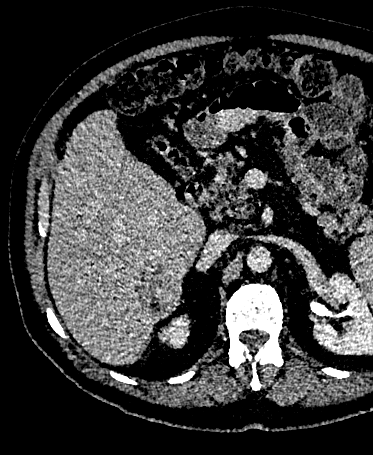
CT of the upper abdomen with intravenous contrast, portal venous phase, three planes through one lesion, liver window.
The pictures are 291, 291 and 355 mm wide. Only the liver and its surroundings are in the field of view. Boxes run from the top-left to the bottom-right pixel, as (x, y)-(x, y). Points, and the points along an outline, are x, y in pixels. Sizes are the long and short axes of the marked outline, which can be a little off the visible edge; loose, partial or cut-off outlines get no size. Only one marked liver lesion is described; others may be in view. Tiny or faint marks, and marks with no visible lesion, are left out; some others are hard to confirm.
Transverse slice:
This slice shows a hypoattenuating lesion in the right hepatic lobe. Its attenuation is about 55 HU; the adjacent liver is about 75 HU. It is partially enhancing, ranging from about 5 to 95 HU. It lies at (156, 292).
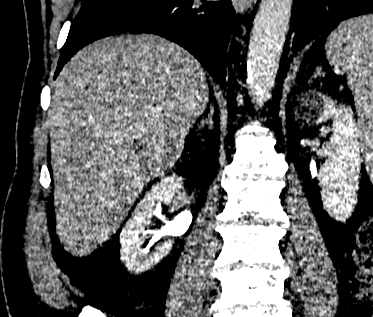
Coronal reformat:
It lies at (156, 153).
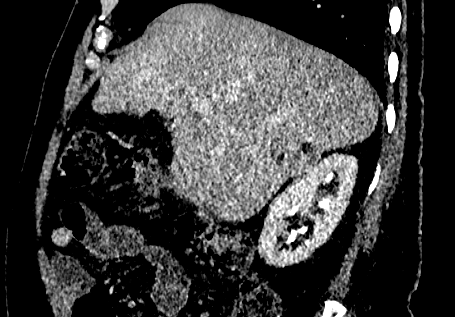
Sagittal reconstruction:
36 x 26 mm. Its edge follows (283, 134) (294, 134) (303, 142) (309, 143) (313, 147) (315, 156) (314, 160) (310, 164) (306, 165) (304, 168) (295, 172) (290, 171) (284, 165) (279, 164) (271, 153) (272, 142) (276, 138) (281, 137).
Summary: Hypoattenuating lesion in the right hepatic lobe.